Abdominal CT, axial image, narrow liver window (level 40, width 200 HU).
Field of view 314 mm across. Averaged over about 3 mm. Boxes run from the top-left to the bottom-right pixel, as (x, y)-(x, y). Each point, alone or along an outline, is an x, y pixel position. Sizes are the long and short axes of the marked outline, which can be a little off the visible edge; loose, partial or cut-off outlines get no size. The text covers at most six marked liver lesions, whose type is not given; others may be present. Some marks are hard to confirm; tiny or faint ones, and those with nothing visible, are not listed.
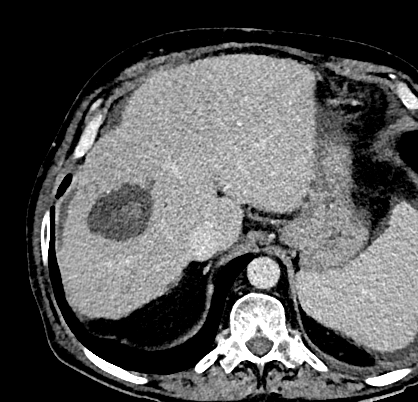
FINDINGS: A hypoattenuating lesion is seen in the right liver lobe; it measures about 53 by 40 mm on this slice. Its attenuation is about 10 HU; the adjacent liver is about 65 HU. It is well circumscribed. It lies within (88, 183)-(152, 240).
Conclusion: Hypoattenuating lesion in the right liver lobe, 5.3 cm on this slice.